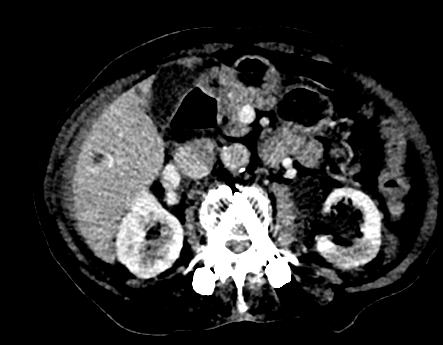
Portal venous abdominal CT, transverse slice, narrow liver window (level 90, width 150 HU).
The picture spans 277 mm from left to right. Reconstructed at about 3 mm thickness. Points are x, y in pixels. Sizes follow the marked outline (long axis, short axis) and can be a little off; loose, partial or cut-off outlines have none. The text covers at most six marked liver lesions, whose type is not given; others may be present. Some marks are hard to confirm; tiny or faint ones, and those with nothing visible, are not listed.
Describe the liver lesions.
Two marked liver lesions are seen on this slice. (1) 0.8 cm hypoattenuating lesion in the right liver lobe, at (97, 158). (2) 0.8 cm hypoattenuating lesion in the liver, at (138, 92). Lesion 2 is too small to characterize.